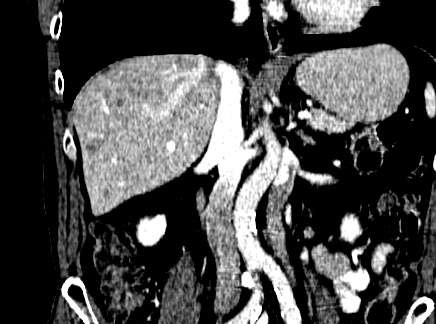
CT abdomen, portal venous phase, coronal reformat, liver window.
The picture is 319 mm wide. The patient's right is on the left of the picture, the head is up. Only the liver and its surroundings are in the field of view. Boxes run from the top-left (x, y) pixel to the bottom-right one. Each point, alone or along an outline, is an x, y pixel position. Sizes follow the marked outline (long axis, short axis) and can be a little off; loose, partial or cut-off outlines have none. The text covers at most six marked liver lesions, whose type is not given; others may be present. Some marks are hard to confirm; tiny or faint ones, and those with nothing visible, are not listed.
This plane shows two marked liver lesions. (1) 0.9 x 0.7 cm hypoattenuating lesion in the right liver lobe, within (86, 143) to (98, 151). (2) Hypoattenuating focal lesion, 0.4 cm, in the right lobe, within (118, 100) to (122, 105). Both are too small to characterize.